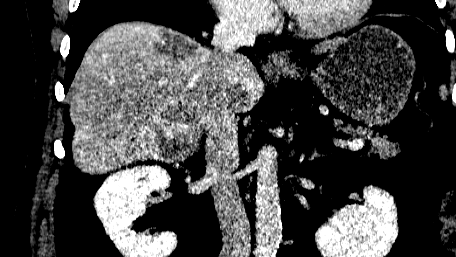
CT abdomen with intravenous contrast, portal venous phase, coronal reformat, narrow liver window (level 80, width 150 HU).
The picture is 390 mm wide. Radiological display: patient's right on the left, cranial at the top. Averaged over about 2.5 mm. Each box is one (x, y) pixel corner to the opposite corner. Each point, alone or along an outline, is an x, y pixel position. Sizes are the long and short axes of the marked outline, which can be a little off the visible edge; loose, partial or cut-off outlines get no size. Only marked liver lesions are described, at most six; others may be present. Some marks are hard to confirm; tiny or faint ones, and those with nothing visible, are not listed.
This plane shows three marked liver lesions. (1) Hypoattenuating mass lesion, mostly in the right hepatic lobe, at (180, 138). (2) 3.6 x 2.5 cm oval hypoattenuating, poorly enhancing lesion mainly in the right lobe, subcapsular, within (154, 29) to (196, 60). (3) 2.1 x 1.7 cm hypoattenuating, poorly enhancing lesion in the liver, within (228, 84) to (248, 107). Lesion 1's attenuation is about 65 HU; the adjacent liver is about 90 HU. It is partially enhancing, ranging from about 30 to 115 HU.